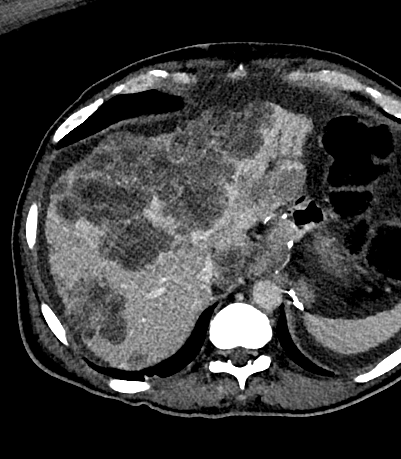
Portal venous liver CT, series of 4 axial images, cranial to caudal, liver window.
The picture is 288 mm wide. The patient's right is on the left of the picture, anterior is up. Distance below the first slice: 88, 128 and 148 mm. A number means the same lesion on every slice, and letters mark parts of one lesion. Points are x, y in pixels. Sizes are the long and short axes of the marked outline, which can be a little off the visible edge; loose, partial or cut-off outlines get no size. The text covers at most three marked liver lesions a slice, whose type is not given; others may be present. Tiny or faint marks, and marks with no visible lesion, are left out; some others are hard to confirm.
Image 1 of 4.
This slice shows four marked areas, which belong to three liver lesions. (1a) Large hypoattenuating part in the liver, at (193, 181). (2) Poorly enhancing, hypoattenuating mass lesion, 54 by 44 mm, in the right hepatic lobe, toward the back, at (96, 311). (1b) Hypoattenuating, poorly enhancing part, 29 by 21 mm, in the liver, at (228, 262). Part 1a is hypoattenuating to the liver parenchyma by about 50 HU (55 versus 105 HU). It enhances only in part, measuring from about 30 to 90 HU.
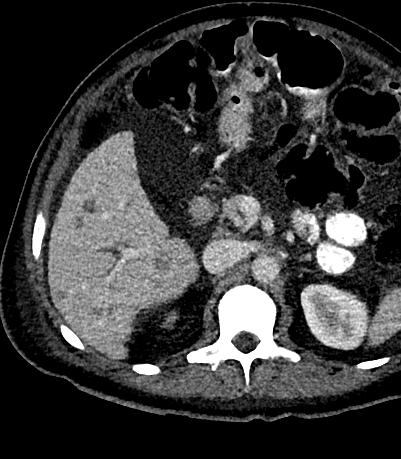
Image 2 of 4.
At least three marked liver lesions are seen on this slice. (3) Rounded hypoattenuating focal lesion, 13 by 11 mm, in the right hepatic lobe, at (162, 264). (4) 10 by 9 mm hypoattenuating lesion in the right lobe, at (89, 206). (5) 5 mm hypoattenuating lesion in the right lobe, at (79, 223). Lesion 5 is too small to characterize. Lesion 3 measures about 80 HU against about 105 HU in the liver around it.
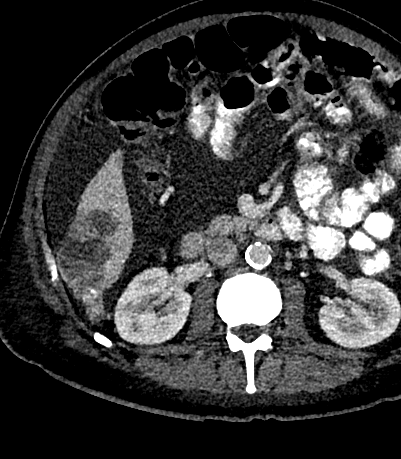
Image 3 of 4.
(6) Oval hypoattenuating lesion in the right lobe, about 62 by 41 mm. It measures about 55 HU against about 105 HU in the liver around it. It enhances only in part, measuring from about 25 to 85 HU.
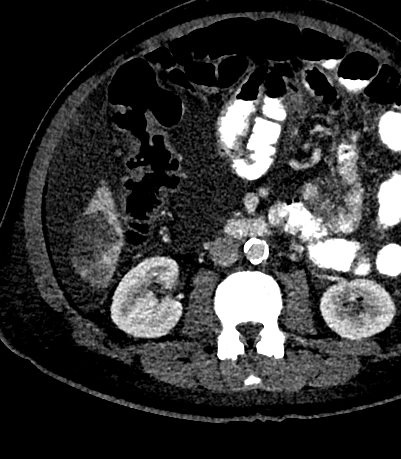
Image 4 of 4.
(6) A mass lesion is seen in the right lobe. It lies at (92, 236).
Impression: Seven marked liver lesions are seen on these slices in both lobes.